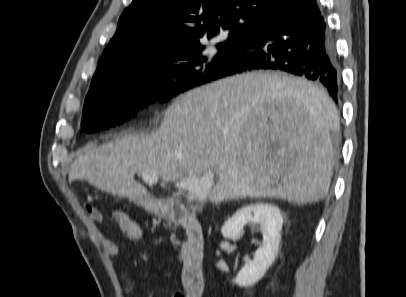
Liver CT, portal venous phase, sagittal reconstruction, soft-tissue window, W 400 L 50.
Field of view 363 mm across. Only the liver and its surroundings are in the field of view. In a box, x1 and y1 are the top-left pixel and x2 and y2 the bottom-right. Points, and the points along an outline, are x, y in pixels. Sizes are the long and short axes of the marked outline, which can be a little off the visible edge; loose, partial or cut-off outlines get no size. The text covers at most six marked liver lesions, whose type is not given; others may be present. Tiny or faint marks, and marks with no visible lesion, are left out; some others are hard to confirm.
On this image: A large hypoattenuating mass lesion is seen in the right liver lobe. It is hypoattenuating to the liver parenchyma by about 20 HU (75 versus 95 HU). Location on the image: (279, 151).
Impression: Large hypoattenuating mass lesion in the right liver lobe on this plane.